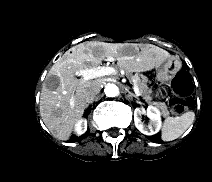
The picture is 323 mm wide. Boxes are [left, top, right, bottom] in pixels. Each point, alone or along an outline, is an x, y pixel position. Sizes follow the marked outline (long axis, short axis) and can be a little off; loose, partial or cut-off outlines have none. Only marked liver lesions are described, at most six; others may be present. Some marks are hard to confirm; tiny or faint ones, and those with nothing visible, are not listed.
Portal venous liver CT, axial slice, liver window, W 150 L 90.
This slice shows at least five marked areas, which belong to at least four liver lesions. (1) Rounded hypoattenuating lesion, 2.6 x 2.5 cm, in the right lobe, within [44, 75, 60, 90]. (2a) Ovoid hypoattenuating part in the left lobe, at (127, 50). This slice passes near its lower end. (3) Hypoattenuating lesion, 2.2 x 2.1 cm, mainly in the left lobe, within [91, 45, 104, 57]. (4) 1.8 x 1.5 cm rounded faintly hypoattenuating lesion in the right hepatic lobe, within [51, 107, 62, 117]. (2b) Oval hypoattenuating part in the liver, at (87, 64). It is larger on the slices above. Lesion 1 is hypoattenuating to the liver parenchyma by about 35 HU (80 versus 115 HU).